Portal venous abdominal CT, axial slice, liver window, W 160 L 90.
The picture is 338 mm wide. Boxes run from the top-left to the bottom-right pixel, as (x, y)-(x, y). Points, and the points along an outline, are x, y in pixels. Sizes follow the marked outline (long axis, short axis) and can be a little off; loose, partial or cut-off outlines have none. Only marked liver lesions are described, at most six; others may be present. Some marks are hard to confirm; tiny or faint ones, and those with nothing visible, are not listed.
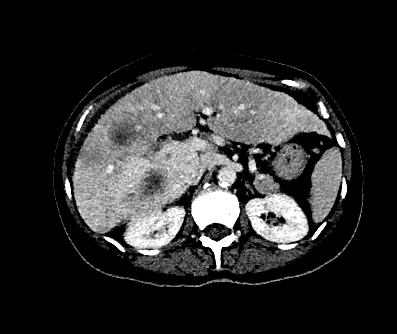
Findings: Two marked liver lesions are seen on this slice. (1) Hypoattenuating lesion in the right lobe, at (154, 183). (2) 2.1 x 1.9 cm round hypoattenuating, poorly enhancing lesion in the right liver lobe, outline (122, 123) (130, 124) (133, 127) (135, 132) (134, 138) (127, 144) (118, 144) (112, 139) (111, 136) (111, 133) (114, 128). Lesion 1 is hypoattenuating to the liver parenchyma by about 55 HU (65 versus 120 HU).
Impression: Two liver lesions in the right lobe on this slice.